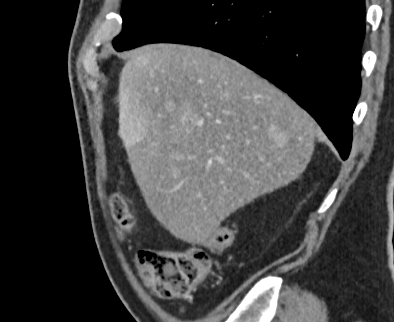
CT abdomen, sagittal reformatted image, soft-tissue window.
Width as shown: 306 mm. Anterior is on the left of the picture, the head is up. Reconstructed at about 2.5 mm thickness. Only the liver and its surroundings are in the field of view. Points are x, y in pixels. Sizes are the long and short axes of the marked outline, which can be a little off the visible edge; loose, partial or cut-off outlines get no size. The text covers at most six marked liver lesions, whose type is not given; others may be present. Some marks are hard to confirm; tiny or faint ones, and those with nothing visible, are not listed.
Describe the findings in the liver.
Hyperattenuating lesion in the right hepatic lobe, toward the back.
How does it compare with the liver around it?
It measures about 100 HU against about 55 HU in the liver around it.
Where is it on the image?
Position: (279, 138).